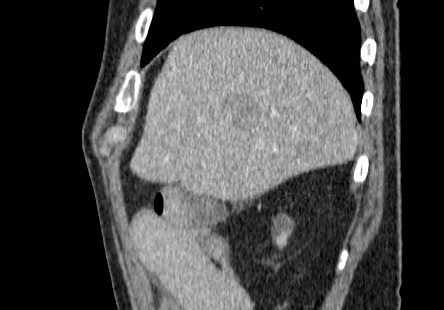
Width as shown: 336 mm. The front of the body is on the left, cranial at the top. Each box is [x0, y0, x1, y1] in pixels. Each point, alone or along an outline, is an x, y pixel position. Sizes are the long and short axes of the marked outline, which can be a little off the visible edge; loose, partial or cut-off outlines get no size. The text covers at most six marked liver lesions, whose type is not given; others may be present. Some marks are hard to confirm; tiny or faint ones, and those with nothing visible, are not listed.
Liver CT with intravenous contrast, portal venous phase, sagittal reformatted image, abdominal window (level 40, width 400 HU).
Two focal liver lesions are marked on this plane. (1) 32 by 26 mm hypoattenuating lesion in the right lobe, within [222, 93, 259, 130]. (2) 21 by 16 mm hypoattenuating focal lesion in the right liver lobe, within [296, 141, 321, 160]. Lesion 1's attenuation is about 75 HU; the adjacent liver is about 100 HU.